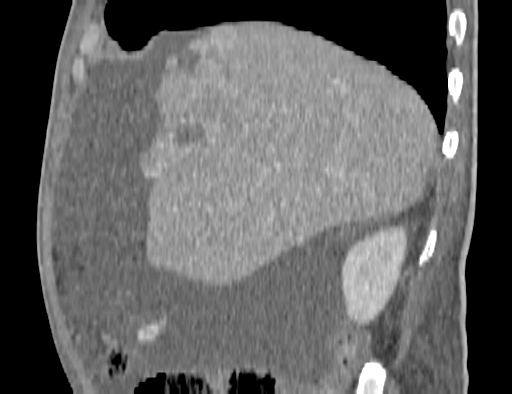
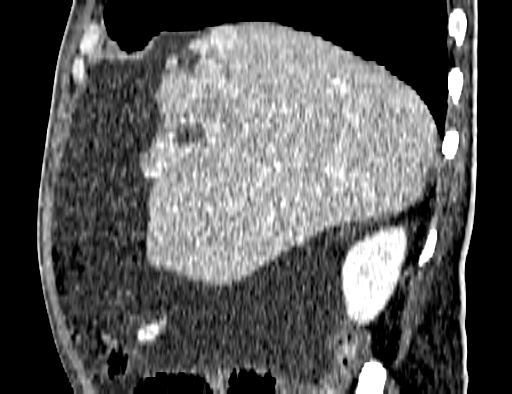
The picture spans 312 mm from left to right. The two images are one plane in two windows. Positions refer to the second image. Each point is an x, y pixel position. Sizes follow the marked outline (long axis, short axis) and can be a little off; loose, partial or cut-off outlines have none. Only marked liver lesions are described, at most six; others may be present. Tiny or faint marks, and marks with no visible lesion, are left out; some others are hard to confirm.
CT of the upper abdomen with intravenous contrast, portal venous phase, sagittal reconstruction, shown in an abdominal window and a narrow liver window.
Findings: This plane shows at least three marked areas, which belong to at least two liver lesions. (1a) Large heterogeneously enhancing part in the right hepatic lobe, at (180, 90). (1b) Part with heterogeneous enhancement in the right hepatic lobe, at (184, 146). (2) Hyperattenuating lesion, in the right hepatic lobe, at (338, 86). Part 1a enhances only in part, measuring from about 30 to 105 HU. It could be a cluster of lesions or two adjacent lesions that have merged.
Summary: Multiple liver lesions in the right lobe.